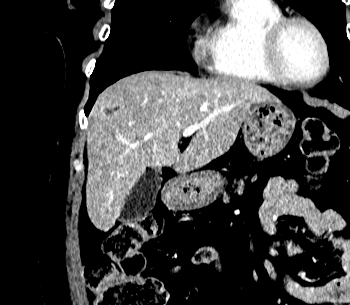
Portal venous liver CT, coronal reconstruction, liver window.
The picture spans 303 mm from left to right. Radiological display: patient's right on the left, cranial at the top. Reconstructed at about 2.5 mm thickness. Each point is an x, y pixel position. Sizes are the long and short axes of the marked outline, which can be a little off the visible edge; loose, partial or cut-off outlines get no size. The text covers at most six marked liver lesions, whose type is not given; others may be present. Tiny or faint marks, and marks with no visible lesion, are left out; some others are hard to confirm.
{"findings": "There is an ovoid hypoattenuating, poorly enhancing lesion in the right hepatic lobe, measuring about 11 by 6 mm.", "appearance": "It is hypoattenuating to the liver parenchyma by about 35 HU (50 versus 85 HU).", "position": "(109, 110).", "impression": "Ovoid hypoattenuating, poorly enhancing lesion in the right hepatic lobe, up to 1.1 cm here."}